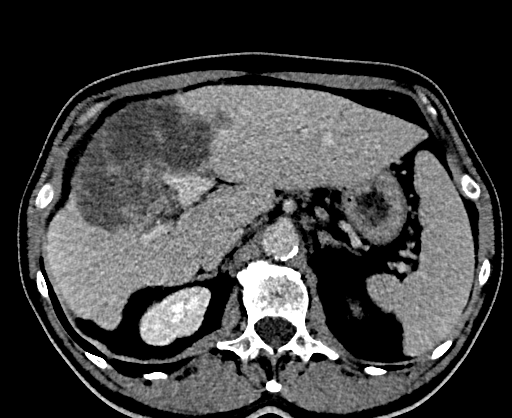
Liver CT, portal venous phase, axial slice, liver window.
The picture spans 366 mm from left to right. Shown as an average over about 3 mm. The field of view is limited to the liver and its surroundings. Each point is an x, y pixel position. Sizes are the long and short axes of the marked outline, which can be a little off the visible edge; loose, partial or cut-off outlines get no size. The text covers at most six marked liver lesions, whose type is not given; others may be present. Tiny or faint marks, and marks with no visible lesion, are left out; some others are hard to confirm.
This slice shows two marked liver lesions. (1) 113 by 74 mm hypoattenuating, poorly enhancing mass lesion mostly in the right hepatic lobe, at (120, 182). (2) Round hypoattenuating lesion, 12 by 11 mm, in the left lobe, at (220, 120). Lesion 1's attenuation is about 45 HU; the adjacent liver is about 95 HU.